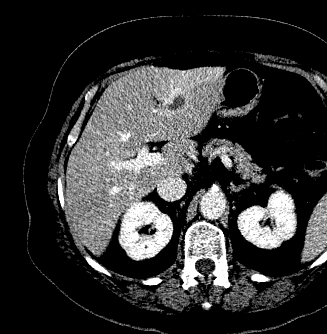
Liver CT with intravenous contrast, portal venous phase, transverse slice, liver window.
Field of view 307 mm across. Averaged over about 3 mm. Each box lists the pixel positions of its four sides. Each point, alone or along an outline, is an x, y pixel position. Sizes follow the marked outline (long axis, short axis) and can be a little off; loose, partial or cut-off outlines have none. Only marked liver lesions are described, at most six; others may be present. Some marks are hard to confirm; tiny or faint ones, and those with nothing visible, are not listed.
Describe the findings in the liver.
Poorly enhancing, hypoattenuating focal lesion in the left lobe.
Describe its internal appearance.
It is hypoattenuating to the liver parenchyma by about 55 HU (40 versus 95 HU).
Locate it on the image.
Position: (175, 102).